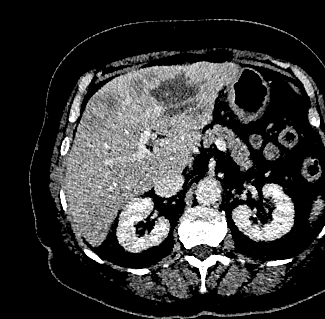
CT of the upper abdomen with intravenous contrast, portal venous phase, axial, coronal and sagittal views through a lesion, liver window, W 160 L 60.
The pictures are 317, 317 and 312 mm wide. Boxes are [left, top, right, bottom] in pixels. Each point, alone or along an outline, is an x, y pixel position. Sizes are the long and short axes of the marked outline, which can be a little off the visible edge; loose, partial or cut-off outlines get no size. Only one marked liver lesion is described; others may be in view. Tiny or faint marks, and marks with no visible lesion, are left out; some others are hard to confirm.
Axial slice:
There is a faintly hypoattenuating lesion mostly in the right hepatic lobe, subcapsular. It is hypoattenuating to the liver parenchyma by about 15 HU (65 versus 80 HU). Location on the image: (101, 110).
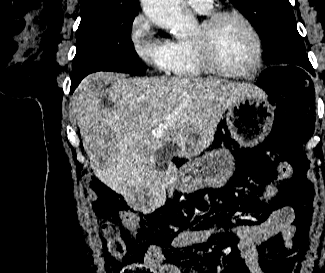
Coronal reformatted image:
45 x 30 mm. Location on the image: [84, 123, 116, 167].
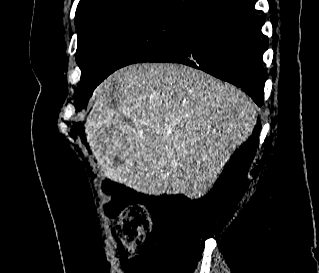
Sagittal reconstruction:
It lies at (110, 141).
IMPRESSION: Faintly hypoattenuating lesion mostly in the right hepatic lobe.